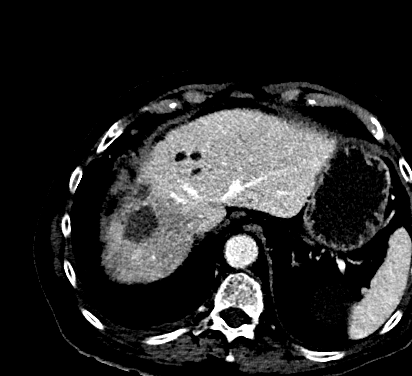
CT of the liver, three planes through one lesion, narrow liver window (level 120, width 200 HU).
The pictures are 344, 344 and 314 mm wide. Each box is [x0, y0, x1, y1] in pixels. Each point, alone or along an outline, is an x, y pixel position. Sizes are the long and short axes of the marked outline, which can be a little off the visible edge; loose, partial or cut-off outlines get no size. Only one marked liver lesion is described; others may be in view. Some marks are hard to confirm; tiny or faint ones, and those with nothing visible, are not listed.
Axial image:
Hypoattenuating mass lesion in the liver, about 34 x 29 mm. It measures about 60 HU against about 130 HU in the liver around it. It is well defined. Its outline runs through 141,206 149,206 152,209 158,224 154,234 151,237 139,242 135,242 123,236 124,226 122,222 126,214.
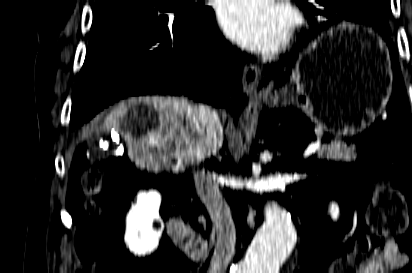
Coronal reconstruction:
36 x 31 mm. Its edge follows 127,102 150,102 150,104 153,105 154,108 156,108 158,114 159,122 157,128 154,128 153,131 148,131 147,134 144,135 144,137 131,137 130,134 123,134 123,132 120,131 119,128 119,120 120,117 122,116.
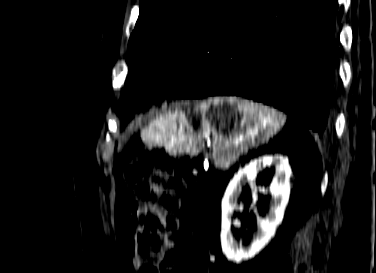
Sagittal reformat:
34 x 27 mm. Its outline runs through 211,102 234,102 234,104 237,105 237,107 241,111 242,116 238,131 236,131 235,134 232,134 231,137 223,137 222,134 218,134 214,126 211,125 211,123 207,119 206,111 208,105 210,105.
Conclusion: The lesion has a longest axial diameter of 38 mm over all slices, spans 30 mm from top to bottom and holds about 16 mL.